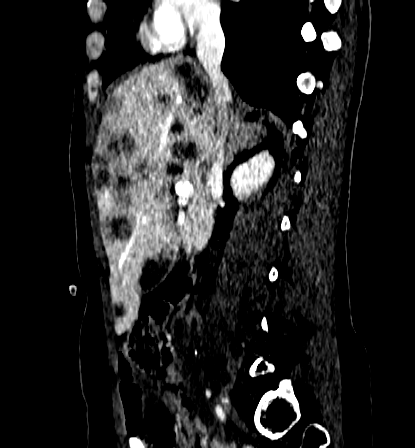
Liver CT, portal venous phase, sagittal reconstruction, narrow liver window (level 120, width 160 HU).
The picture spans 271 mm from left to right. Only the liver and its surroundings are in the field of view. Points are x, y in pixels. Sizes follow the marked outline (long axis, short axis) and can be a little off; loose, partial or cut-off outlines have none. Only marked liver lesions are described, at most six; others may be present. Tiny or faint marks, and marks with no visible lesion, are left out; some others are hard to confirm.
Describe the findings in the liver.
There are at least six marked areas on this plane; they are parts of at least five liver lesions. (1a) Large hypoattenuating part in the liver, at (120, 165). (2) Hypoattenuating mass, 3.9 x 2.0 cm, in the liver, at (197, 90). (1b) Poorly enhancing, hypoattenuating part in the liver, 2.7 x 1.9 cm overall, at (183, 151). (3) Rounded hypoattenuating, poorly enhancing lesion, 1.1 x 1.0 cm, in the liver, at (176, 128). (4) Hypoattenuating focal lesion, 0.9 cm, in the liver, at (162, 98). (5) 0.8 cm hypoattenuating focal lesion in the liver, at (119, 309).
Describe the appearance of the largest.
Part 1a is hypoattenuating to the liver parenchyma by about 55 HU (90 versus 145 HU). It enhances unevenly, from about 50 to 135 HU. It may consist of adjoining lesions.